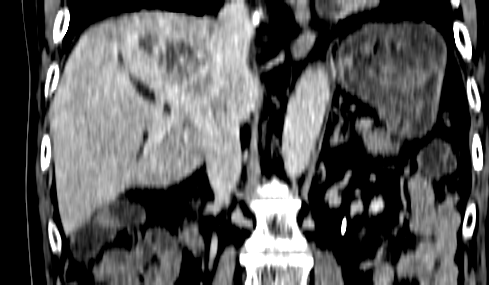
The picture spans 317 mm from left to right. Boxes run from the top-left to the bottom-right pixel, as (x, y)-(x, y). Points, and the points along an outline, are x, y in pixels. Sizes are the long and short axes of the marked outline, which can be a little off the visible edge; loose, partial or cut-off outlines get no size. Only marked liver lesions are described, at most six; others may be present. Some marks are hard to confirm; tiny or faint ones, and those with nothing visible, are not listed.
Liver CT, coronal reformatted image, liver window.
FINDINGS: A large hypoattenuating mass lesion is seen mostly in the right hepatic lobe. It measures about 80 HU against about 105 HU in the liver around it. It is heterogeneous, ranging from about 45 to 105 HU. It may consist of adjoining lesions. Position: (185, 60).
Impression: Large hypoattenuating mass lesion mostly in the right hepatic lobe.